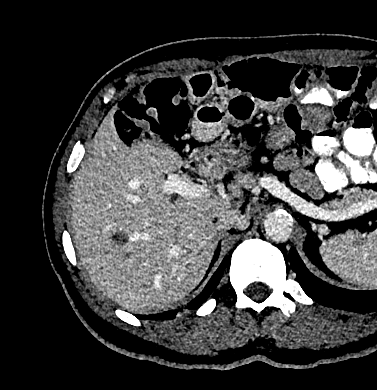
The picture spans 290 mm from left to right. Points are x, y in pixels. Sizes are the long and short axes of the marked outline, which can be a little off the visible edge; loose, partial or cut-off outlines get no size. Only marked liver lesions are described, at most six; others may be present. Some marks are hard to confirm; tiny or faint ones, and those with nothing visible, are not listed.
CT of the upper abdomen, portal venous phase, transverse slice, liver window.
On this image: Hypoattenuating, poorly enhancing lesion in the right liver lobe, about 13 x 12 mm. It measures about 55 HU against about 115 HU in the liver around it. Its margin is well defined. Location on the image: (119, 239).
IMPRESSION: Hypoattenuating, poorly enhancing lesion, 1.3 cm, in the right liver lobe.